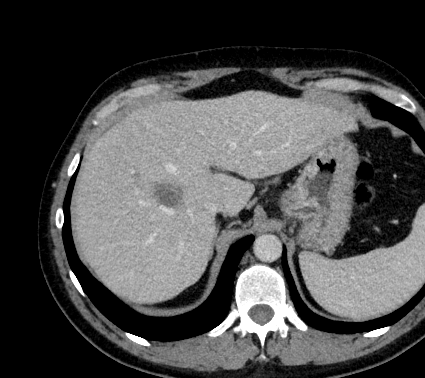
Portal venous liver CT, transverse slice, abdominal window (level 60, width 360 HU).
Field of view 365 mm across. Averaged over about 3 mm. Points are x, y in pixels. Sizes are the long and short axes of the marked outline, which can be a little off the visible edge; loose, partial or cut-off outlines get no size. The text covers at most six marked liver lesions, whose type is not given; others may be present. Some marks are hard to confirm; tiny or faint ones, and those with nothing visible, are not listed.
Description: A hypoattenuating, poorly enhancing focal lesion is seen mainly in the right lobe; it measures about 2.7 x 2.1 cm on this slice. Its attenuation is about 45 HU; the adjacent liver is about 110 HU.
Impression: Hypoattenuating, poorly enhancing focal lesion mainly in the right lobe, up to 2.7 cm here.